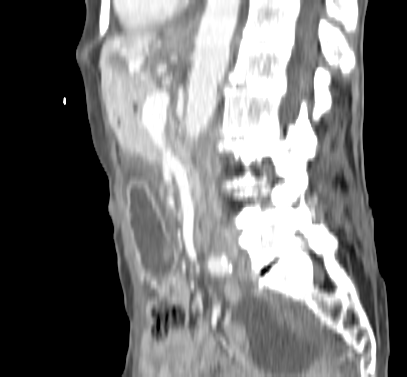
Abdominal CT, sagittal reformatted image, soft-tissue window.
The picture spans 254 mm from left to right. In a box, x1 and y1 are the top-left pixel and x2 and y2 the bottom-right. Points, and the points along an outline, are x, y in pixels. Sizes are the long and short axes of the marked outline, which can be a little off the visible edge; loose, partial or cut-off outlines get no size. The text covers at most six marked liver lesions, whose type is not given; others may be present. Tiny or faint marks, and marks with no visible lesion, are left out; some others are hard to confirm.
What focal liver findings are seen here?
An oval hypoattenuating lesion is seen in the left liver lobe; it measures about 1.4 x 1.1 cm on this plane.
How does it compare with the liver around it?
It is hypoattenuating to the liver parenchyma by about 55 HU (95 versus 150 HU). It is well defined.
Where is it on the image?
It lies within x1=109 y1=52 x2=127 y2=71.